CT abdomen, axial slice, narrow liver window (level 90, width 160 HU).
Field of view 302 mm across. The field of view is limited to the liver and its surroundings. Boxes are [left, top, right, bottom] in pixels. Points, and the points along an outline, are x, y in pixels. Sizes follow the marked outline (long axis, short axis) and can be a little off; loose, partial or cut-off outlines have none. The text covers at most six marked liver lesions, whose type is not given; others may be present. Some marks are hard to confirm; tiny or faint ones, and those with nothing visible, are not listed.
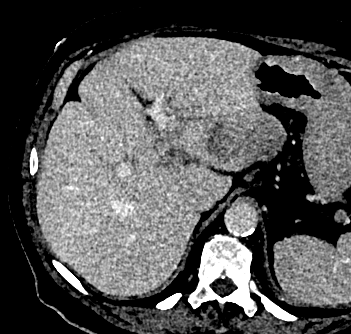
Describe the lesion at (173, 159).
Hypoattenuating lesion in the liver. It measures about 80 HU against about 100 HU in the liver around it.
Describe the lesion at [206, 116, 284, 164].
Ovoid hypoattenuating lesion in the left lobe, subcapsular, about 69 x 40 mm. It is hypoattenuating to the liver parenchyma by about 20 HU (80 versus 100 HU).